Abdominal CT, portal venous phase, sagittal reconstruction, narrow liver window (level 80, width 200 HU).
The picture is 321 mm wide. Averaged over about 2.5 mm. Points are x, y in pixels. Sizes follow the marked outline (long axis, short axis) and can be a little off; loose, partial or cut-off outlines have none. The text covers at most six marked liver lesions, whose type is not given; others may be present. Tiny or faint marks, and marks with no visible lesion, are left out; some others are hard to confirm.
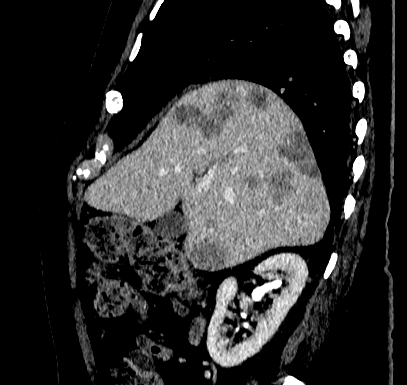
This plane shows five marked areas, which belong to three liver lesions. (1) Lobulated hypoattenuating lesion in the right lobe, 5.3 x 3.1 cm overall, at (209, 115). (2a) Hypoattenuating part, 6.0 x 3.2 cm overall, in the right lobe, toward the back, subcapsular, at (294, 150). (2b) Hypoattenuating part, 2.9 x 2.3 cm, in the right hepatic lobe, abutting the liver capsule, at (206, 255). (3) Round hypoattenuating, poorly enhancing lesion, 1.9 x 1.8 cm, in the right lobe, subcapsular, at (258, 97). (2c) 1.2 x 1.1 cm rounded hypoattenuating part in the right liver lobe, at (251, 181). Lesion 1's attenuation is about 65 HU; the adjacent liver is about 100 HU. Its outline is notched, as when neighboring lesions touch.